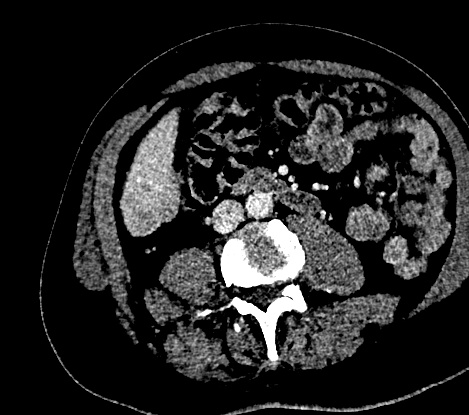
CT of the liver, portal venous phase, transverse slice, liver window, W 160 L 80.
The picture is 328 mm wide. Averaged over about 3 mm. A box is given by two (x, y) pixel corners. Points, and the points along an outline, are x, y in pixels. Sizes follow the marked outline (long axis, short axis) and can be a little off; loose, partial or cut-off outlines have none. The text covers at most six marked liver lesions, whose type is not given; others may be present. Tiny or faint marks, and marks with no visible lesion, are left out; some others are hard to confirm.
FINDINGS: This slice shows a round hypoattenuating focal lesion in the liver. This slice passes near its lower end. Its attenuation is about 80 HU; the adjacent liver is about 100 HU. Location on the image: (146, 221).
Impression: Round hypoattenuating focal lesion in the liver on this slice.